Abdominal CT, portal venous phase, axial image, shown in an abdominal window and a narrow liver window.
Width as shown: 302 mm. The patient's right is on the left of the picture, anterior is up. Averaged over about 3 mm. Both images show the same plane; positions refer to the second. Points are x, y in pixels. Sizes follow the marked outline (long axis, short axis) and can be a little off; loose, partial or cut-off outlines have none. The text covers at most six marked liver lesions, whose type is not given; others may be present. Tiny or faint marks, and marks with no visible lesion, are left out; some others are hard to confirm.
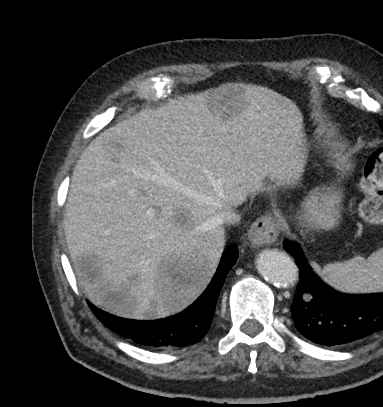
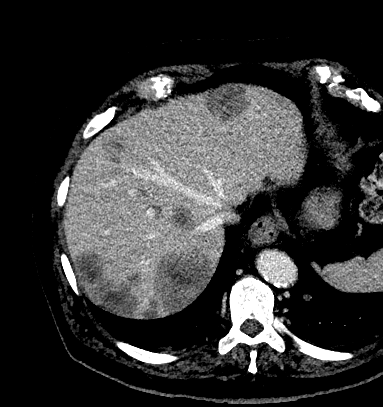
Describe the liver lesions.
There are six marked areas on this slice; they are parts of five liver lesions. (1a) 71 x 42 mm hypoattenuating, poorly enhancing part mainly in the right lobe, at (178, 278). (1b) Lobulated poorly enhancing, hypoattenuating part, 64 x 38 mm overall, in the right hepatic lobe, subcapsular, at (119, 297). (2) Round hypoattenuating, poorly enhancing lesion, 34 x 28 mm, in the left lobe, subcapsular, at (229, 101). (3) Hypoattenuating focal lesion, in the right lobe, anteriorly, at (114, 145). This slice passes near its upper end. (4) Hypoattenuating, poorly enhancing focal lesion, 19 x 15 mm, in the liver, at (182, 217). (5) Hypoattenuating lesion in the left liver lobe, at (267, 181).
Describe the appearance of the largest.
Part 1a's attenuation is about 60 HU; the adjacent liver is about 95 HU.